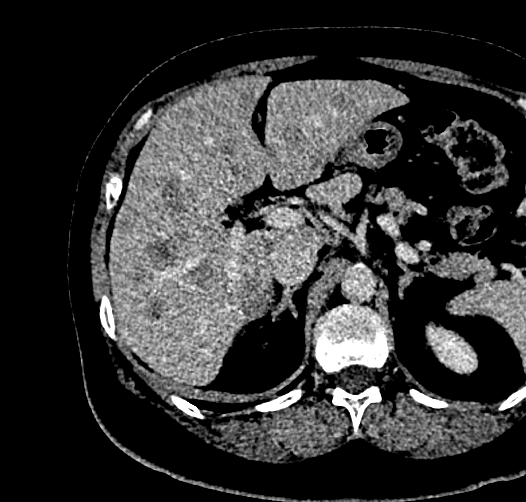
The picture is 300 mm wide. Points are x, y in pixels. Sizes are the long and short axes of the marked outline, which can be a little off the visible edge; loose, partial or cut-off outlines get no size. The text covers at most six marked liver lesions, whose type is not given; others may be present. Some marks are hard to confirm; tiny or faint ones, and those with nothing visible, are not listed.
CT abdomen, portal venous phase, axial slice, narrow liver window (level 70, width 160 HU).
Description: This slice shows at least six marked areas, which belong to at least five liver lesions. (1) Hypoattenuating lesion in the right lobe, subcapsular, at (257, 296). (2a) Hypoattenuating part in the right lobe, at (171, 190). It is larger on the slices below. (3) 18 by 17 mm rounded hypoattenuating focal lesion in the right liver lobe, at (164, 252). (2b) Rounded hypoattenuating part, in the right lobe, at (202, 275). This slice passes near its upper end. (4) Round poorly enhancing, hypoattenuating focal lesion, 11 by 10 mm, in the right liver lobe, at (154, 309). (5) Hypoattenuating focal lesion, in the right lobe, at (139, 277). Lesion 1 is hypoattenuating to the liver parenchyma by about 20 HU (60 versus 80 HU).
IMPRESSION: Multiple liver lesions in the right lobe. All are hypoattenuating to the liver.